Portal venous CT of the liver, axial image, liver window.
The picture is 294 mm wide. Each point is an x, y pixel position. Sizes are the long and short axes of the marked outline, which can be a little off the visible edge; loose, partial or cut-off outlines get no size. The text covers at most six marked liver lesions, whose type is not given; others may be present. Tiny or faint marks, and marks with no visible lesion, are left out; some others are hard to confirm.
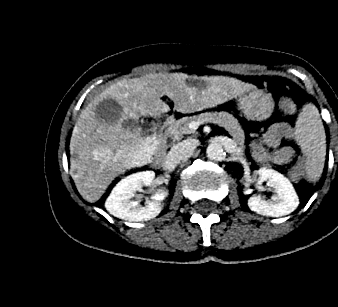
FINDINGS: Three focal liver lesions are marked on this slice. (1) Lobulated poorly enhancing, hypoattenuating mass in the right lobe, anteriorly, 41 by 24 mm overall, at (108, 111). (2) Hyperattenuating mass, in the right liver lobe, abutting the liver capsule, at (145, 149). It is larger on the slices above. (3) 18 by 9 mm hypoattenuating, poorly enhancing lesion in the left lobe, at (198, 83). Lesion 1 is hypoattenuating to the liver parenchyma by about 45 HU (50 versus 95 HU). It could be a cluster of lesions or two adjacent lesions that have merged.
Conclusion: Three liver lesions in both lobes on this slice.